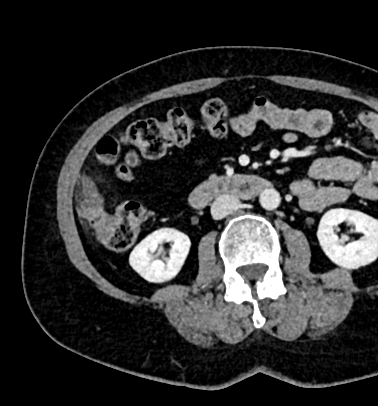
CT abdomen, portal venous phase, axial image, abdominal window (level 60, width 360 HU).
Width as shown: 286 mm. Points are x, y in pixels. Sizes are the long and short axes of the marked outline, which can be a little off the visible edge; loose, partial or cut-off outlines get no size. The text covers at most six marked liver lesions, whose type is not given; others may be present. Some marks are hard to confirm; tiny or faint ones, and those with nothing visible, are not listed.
On this image: A lesion is seen in the right lobe, abutting the liver capsule. This slice passes near its lower end. Location on the image: (90, 199).
IMPRESSION: Lesion in the right lobe on this slice.